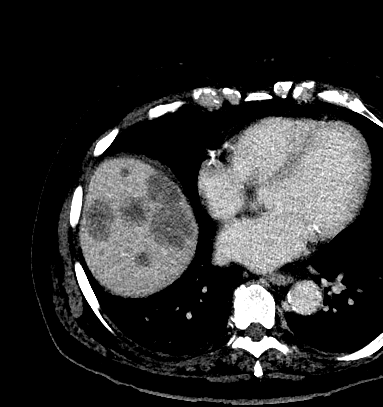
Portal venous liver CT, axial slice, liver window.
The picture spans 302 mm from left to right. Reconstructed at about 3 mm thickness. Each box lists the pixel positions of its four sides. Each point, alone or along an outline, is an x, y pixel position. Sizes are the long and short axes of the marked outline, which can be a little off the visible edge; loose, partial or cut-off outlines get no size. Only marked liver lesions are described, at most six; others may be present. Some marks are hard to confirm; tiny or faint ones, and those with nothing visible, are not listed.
Description: Three focal liver lesions are marked on this slice. (1) Hypoattenuating, poorly enhancing mass lesion, 8.8 x 5.3 cm overall, mainly in the right lobe, outline (154, 173) (164, 174) (177, 187) (181, 205) (191, 219) (193, 235) (182, 247) (159, 244) (146, 223) (130, 224) (119, 217) (115, 219) (105, 240) (97, 240) (89, 235) (84, 227) (84, 215) (90, 202) (101, 198) (116, 210) (126, 198) (144, 197) (147, 193) (147, 179). (2) Round hypoattenuating, poorly enhancing lesion, in the right liver lobe, posteriorly, at (142, 259). This slice passes near its lower end. (3) 0.7 cm hypoattenuating focal lesion in the right liver lobe, outline (124, 168) (126, 168) (129, 171) (129, 173) (125, 176) (121, 174) (121, 170). At this size, lesion 3 is too small to characterize. Lesion 1 measures about 55 HU against about 100 HU in the liver around it. It may consist of adjoining lesions.
Conclusion: Multiple liver lesions in the right lobe, up to 8.8 cm here. All are hypoattenuating to the liver.